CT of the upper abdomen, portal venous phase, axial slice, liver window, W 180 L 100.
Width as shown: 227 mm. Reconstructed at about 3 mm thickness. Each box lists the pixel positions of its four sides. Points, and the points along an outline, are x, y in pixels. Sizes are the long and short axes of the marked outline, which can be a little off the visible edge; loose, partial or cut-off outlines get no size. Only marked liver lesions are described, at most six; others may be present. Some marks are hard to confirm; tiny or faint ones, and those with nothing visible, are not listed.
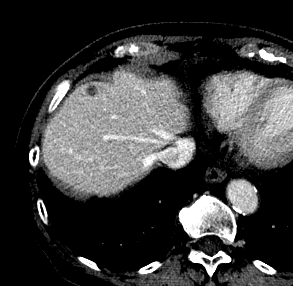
{"findings": "This slice shows a hypoattenuating lesion in the right hepatic lobe, toward the front, about 9 mm. It is too small to characterize.", "position": "(90, 85) (94, 85) (97, 89) (97, 92) (94, 95) (90, 95) (86, 91) (87, 87).", "impression": "Hypoattenuating lesion in the right hepatic lobe, 9 mm on this slice."}